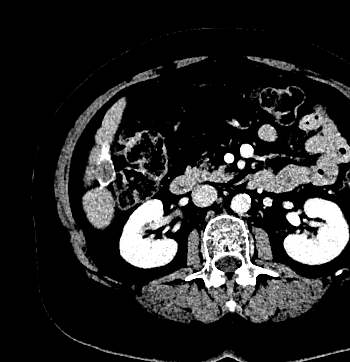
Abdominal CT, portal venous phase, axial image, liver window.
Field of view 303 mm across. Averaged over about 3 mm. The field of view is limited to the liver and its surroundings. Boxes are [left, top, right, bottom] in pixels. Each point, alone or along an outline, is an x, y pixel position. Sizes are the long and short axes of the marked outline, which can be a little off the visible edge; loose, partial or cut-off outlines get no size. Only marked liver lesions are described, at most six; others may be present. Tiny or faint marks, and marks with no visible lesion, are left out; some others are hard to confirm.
Description: This slice shows a hypoattenuating lesion in the right liver lobe, subcapsular. Its attenuation is about 50 HU; the adjacent liver is about 75 HU. It lies at (105, 171).
IMPRESSION: Hypoattenuating lesion in the right liver lobe on this slice.